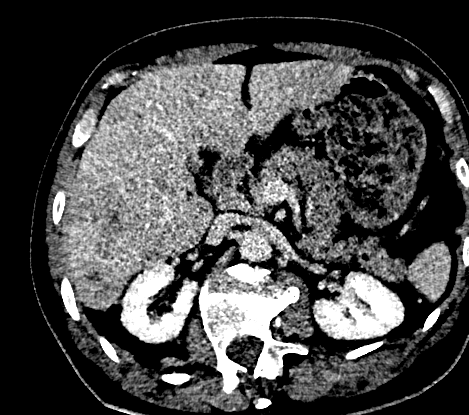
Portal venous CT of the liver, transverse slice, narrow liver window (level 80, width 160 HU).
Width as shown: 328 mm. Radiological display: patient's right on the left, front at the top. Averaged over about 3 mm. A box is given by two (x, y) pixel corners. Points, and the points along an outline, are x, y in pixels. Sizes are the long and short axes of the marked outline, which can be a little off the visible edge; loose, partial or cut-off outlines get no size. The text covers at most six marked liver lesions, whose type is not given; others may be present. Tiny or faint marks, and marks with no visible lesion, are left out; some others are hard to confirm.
FINDINGS: At least three marked liver lesions are seen on this slice. (1) Mildly hypoattenuating mass lesion, in the right hepatic lobe, at (113, 215). (2) Mildly hypoattenuating lesion, in the right liver lobe, at (96, 282). (3) Hypoattenuating focal lesion, in the liver, at (159, 183). This slice passes near its upper end. Lesion 1 is hypoattenuating to the liver parenchyma by about 15 HU (85 versus 100 HU). Its outline is notched, as when neighboring lesions touch.
IMPRESSION: Multiple liver lesions. All are hypoattenuating to the liver.